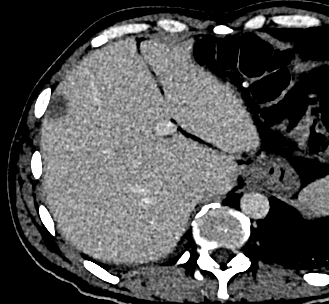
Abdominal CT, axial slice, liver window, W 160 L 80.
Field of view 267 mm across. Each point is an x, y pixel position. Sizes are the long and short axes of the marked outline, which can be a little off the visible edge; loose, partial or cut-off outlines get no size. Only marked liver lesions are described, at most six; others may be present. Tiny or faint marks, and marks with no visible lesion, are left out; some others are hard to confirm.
FINDINGS: Hypoattenuating lesion in the right hepatic lobe, about 21 by 15 mm. It is hypoattenuating to the liver parenchyma by about 45 HU (45 versus 90 HU).
IMPRESSION: Hypoattenuating lesion in the right hepatic lobe, 2.1 cm on this slice.